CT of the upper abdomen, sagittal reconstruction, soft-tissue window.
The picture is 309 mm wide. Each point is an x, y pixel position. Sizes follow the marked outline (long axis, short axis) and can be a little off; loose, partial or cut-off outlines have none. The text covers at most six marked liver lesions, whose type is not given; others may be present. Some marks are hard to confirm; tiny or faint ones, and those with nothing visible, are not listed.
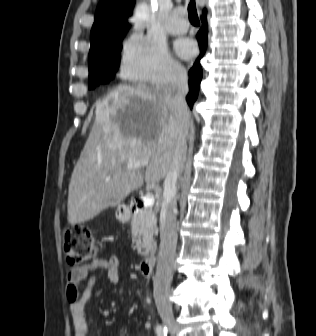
This plane shows a large lobulated hypoattenuating mass mainly in the left lobe. It measures about 55 HU against about 90 HU in the liver around it. It is heterogeneous, ranging from about 25 to 115 HU. It may consist of adjoining lesions. It lies at (140, 120).